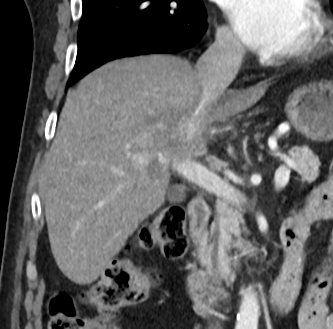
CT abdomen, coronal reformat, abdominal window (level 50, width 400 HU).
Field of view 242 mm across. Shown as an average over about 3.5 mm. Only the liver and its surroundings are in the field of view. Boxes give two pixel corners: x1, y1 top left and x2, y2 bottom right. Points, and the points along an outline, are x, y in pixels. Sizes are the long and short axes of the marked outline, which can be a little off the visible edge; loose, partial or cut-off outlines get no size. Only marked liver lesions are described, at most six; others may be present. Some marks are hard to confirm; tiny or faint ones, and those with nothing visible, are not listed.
{"findings": "One marked liver lesion appears as two separate parts on this plane. (1a) Hypoattenuating part, in the liver, at (166, 139). (1b) 10 by 9 mm hypoattenuating part in the liver, within x1=148 y1=162 x2=160 y2=174.", "appearance": "Part 1a measures about 55 HU against about 75 HU in the liver around it. It may consist of adjoining lesions."}